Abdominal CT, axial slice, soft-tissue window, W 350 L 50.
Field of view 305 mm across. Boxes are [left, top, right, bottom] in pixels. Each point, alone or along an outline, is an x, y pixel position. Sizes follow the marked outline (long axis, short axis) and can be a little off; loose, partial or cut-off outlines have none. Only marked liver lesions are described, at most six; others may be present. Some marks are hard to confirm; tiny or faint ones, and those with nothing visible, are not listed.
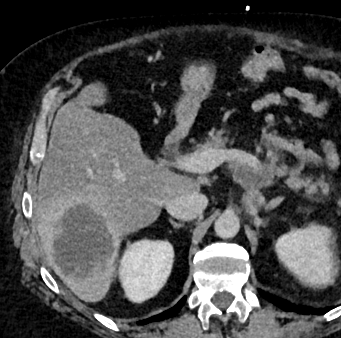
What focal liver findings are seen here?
There is a hypoattenuating mass in the right hepatic lobe, measuring about 66 x 54 mm.
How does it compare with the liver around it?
Its attenuation is about 25 HU; the adjacent liver is about 80 HU.
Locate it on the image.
Its bounding box is [53, 205, 113, 278].